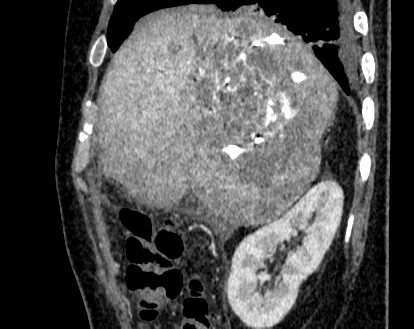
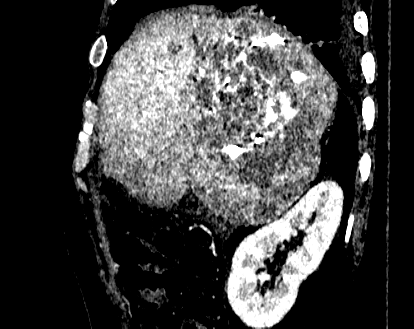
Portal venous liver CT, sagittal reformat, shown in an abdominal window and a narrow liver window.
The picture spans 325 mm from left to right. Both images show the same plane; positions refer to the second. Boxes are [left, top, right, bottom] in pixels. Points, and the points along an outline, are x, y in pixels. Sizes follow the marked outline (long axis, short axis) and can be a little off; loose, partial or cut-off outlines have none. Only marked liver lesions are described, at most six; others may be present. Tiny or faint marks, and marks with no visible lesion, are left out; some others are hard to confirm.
FINDINGS: One marked liver lesion appears as at least two separate parts on this plane. (1a) Large lobulated heterogeneous part, in the right liver lobe, at (259, 136). (1b) Round hypoattenuating part, 10 by 8 mm, in the right lobe, within [169, 43, 180, 52]. Part 1a is heterogeneous, ranging from about 40 to 180 HU. Its outline is notched, as when neighboring lesions touch. A markedly hyperattenuating focus of over 1000 HU lies within it at (233, 150).